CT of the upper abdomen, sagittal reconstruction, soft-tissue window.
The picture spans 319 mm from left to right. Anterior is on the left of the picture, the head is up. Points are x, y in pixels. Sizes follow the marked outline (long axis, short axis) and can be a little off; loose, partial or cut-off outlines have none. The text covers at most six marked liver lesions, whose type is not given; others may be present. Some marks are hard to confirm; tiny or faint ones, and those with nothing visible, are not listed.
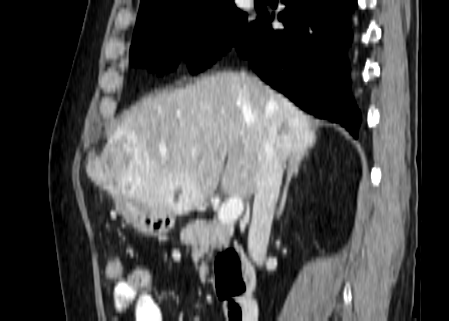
This plane shows three marked liver lesions. (1) 3.7 x 2.8 cm heterogeneous lesion in the left liver lobe, at (107, 168). (2) Lesion in the liver, at (284, 129). Only its margin lies in this plane. (3) Hypoattenuating lesion, in the liver, at (177, 195). Only its margin lies in this plane. Lesion 1 is heterogeneous, ranging from about 80 to 140 HU.